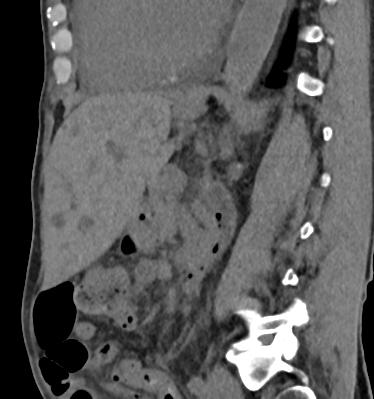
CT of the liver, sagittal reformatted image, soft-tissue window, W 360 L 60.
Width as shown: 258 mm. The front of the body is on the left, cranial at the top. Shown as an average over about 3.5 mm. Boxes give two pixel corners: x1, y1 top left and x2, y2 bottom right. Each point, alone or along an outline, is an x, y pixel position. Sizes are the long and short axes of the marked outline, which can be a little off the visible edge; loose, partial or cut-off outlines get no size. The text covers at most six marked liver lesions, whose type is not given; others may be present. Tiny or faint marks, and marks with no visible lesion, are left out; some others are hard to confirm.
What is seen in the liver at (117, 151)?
Hypoattenuating lesion in the left liver lobe. Only its margin lies in this plane. It measures about 30 HU against about 60 HU in the liver around it.
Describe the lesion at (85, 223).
Round hypoattenuating focal lesion in the left liver lobe. This plane passes near its edge. It is hypoattenuating to the liver parenchyma by about 35 HU (25 versus 60 HU).
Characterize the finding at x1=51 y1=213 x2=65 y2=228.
Round hypoattenuating lesion in the left liver lobe, about 12 by 10 mm. Its attenuation is about 20 HU; the adjacent liver is about 60 HU.